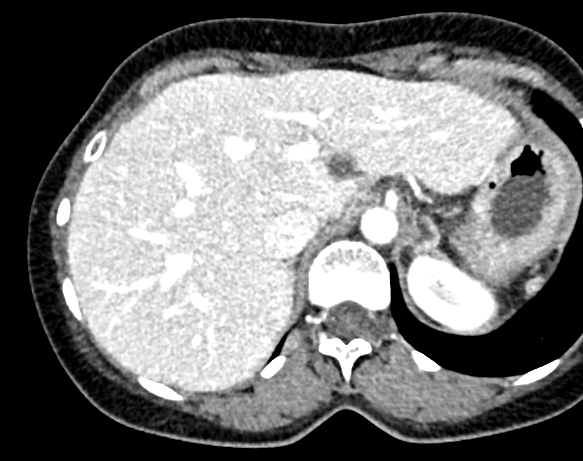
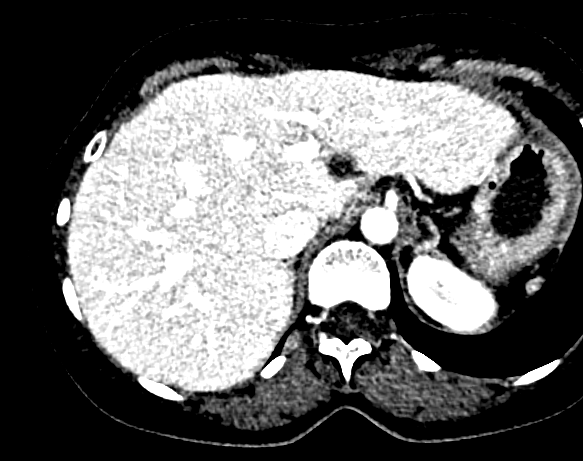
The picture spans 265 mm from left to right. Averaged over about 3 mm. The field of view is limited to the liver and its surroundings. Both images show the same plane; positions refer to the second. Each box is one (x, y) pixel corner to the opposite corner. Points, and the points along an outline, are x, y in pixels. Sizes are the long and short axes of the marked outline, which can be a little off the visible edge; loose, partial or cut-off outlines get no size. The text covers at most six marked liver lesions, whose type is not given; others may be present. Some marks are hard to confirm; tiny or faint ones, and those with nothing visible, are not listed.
CT abdomen, transverse slice, soft-tissue window, then liver window.
There is a rounded hypoattenuating focal lesion in the liver, measuring about 14 by 13 mm. It is hypoattenuating to the liver parenchyma by about 155 HU (45 versus 200 HU). It is well defined. Its outline runs through 335,153 345,153 353,159 355,168 350,177 336,179 329,173 327,164 329,158.